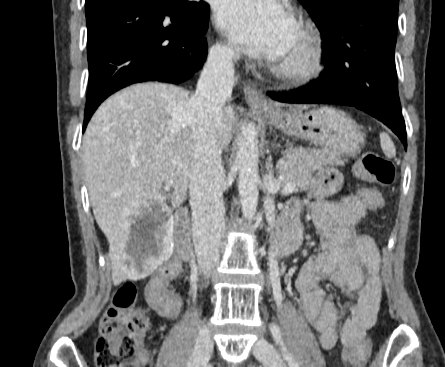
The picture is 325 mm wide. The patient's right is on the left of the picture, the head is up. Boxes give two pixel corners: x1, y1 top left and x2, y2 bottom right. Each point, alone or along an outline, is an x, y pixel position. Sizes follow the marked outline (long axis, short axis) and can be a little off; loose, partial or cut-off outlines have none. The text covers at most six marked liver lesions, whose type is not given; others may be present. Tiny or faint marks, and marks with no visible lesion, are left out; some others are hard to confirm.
CT of the upper abdomen with intravenous contrast, portal venous phase, coronal reconstruction, soft-tissue window, W 400 L 40.
Description: There is a lobulated lesion with heterogeneous contrast enhancement in the right liver lobe, measuring about 60 by 39 mm overall. It is partially enhancing, ranging from about 15 to 140 HU. Its outline is notched, as when neighboring lesions touch. Its outline runs through 149,201 171,209 168,218 173,224 168,229 172,240 168,244 172,250 145,278 129,278 128,267 120,260 128,239 122,219 130,205.
Summary: Lobulated lesion with heterogeneous contrast enhancement in the right liver lobe, up to 6.0 cm here.